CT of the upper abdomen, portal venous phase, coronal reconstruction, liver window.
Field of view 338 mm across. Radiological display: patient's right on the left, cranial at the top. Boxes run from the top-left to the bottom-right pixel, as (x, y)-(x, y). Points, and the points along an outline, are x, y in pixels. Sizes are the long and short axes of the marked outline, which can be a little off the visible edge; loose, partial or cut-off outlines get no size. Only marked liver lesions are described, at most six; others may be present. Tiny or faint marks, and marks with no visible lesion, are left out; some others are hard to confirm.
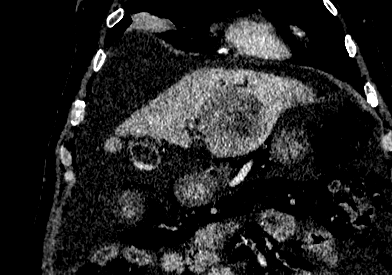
There is a large poorly enhancing, hypoattenuating mass lesion in the left hepatic lobe. It measures about 60 HU against about 95 HU in the liver around it. Location on the image: (232, 115).